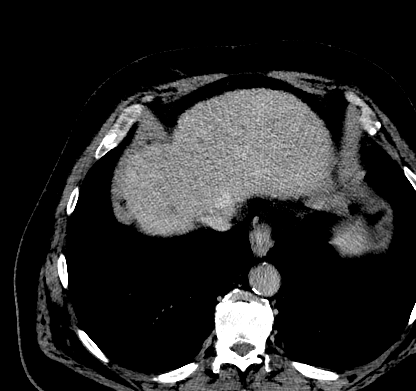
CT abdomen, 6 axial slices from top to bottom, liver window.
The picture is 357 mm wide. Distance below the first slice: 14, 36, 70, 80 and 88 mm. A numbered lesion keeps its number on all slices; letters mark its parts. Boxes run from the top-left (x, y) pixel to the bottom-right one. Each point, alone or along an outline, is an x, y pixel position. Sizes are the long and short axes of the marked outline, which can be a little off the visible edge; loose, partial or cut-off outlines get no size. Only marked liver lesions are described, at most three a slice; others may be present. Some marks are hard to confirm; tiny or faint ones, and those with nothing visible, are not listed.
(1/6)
(1) Hypoattenuating lesion in the liver, about 7 mm. At this size it is too small to characterize. Position: (169, 206) to (176, 212).
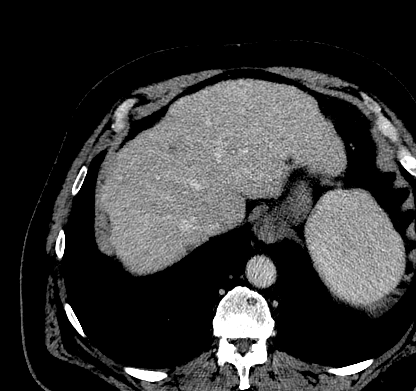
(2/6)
(2) A hypoattenuating lesion is seen in the liver; it measures about 6 mm on this slice. At this size it is too small to characterize. Position: (169, 145) to (175, 151).
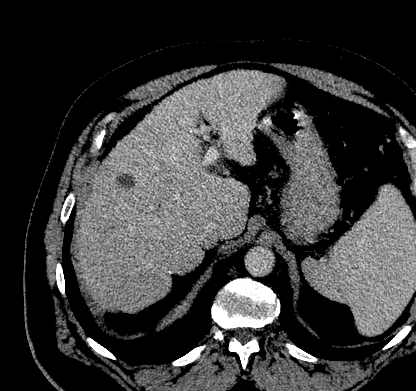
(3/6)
(3) Hypoattenuating lesion in the right lobe, about 17 x 13 mm. Its attenuation is about 15 HU; the adjacent liver is about 70 HU. Location on the image: (116, 173) to (134, 188).
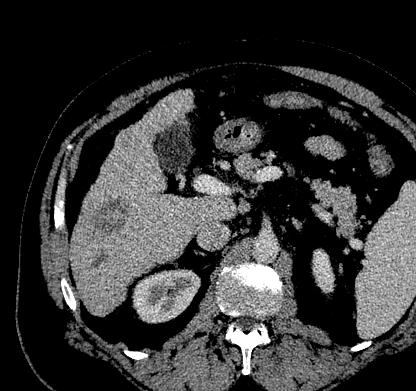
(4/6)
This slice shows two marked liver lesions. (4) 34 x 27 mm hypoattenuating mass in the right hepatic lobe, within (87, 200) to (125, 233). (5) Oval hypoattenuating lesion, 13 x 7 mm, in the right liver lobe, toward the back, within (94, 253) to (106, 265). Lesion 4's attenuation is about 50 HU; the adjacent liver is about 70 HU.
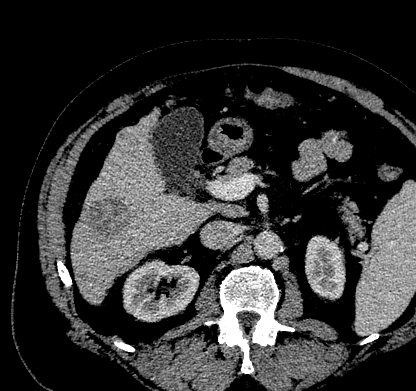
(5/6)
(4) A hypoattenuating lesion is seen in the right lobe; it measures about 38 x 31 mm on this slice. Its attenuation is about 50 HU; the adjacent liver is about 70 HU. Location on the image: (85, 199) to (128, 235).
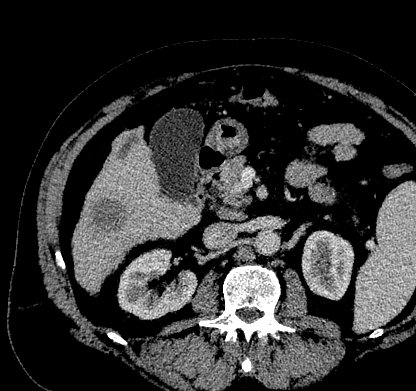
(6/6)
Two marked liver lesions are seen on this slice. (4) Round hypoattenuating mass lesion, 34 x 29 mm, in the right lobe, within (88, 198) to (126, 231). (6) Hypoattenuating lesion, 25 x 11 mm, mostly in the right hepatic lobe, outline 131,133 134,133 139,140 131,146 130,151 124,158 119,158 116,154 117,148. Lesion 4 is hypoattenuating to the liver parenchyma by about 30 HU (45 versus 75 HU).
Impression: Six marked liver lesions are seen on these slices. The largest is 3.9 x 3.3 x 3.8 cm in extent (transverse x anteroposterior x craniocaudal), about 24 mL.